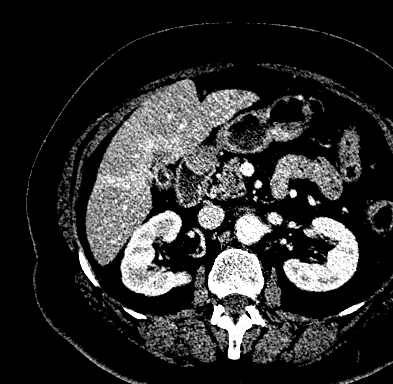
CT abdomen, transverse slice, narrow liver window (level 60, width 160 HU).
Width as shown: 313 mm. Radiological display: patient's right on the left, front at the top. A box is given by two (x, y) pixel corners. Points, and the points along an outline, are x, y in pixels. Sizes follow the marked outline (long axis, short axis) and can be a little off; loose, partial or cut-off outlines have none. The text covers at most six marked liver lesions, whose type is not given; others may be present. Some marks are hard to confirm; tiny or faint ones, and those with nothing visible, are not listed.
- Findings: A hypoattenuating lesion is seen in the liver; it measures about 13 x 12 mm on this slice.
- Appearance: It is hypoattenuating to the liver parenchyma by about 40 HU (50 versus 90 HU).
- Position: Its bounding box is (154, 150)-(169, 164).
- Impression: Hypoattenuating lesion, 1.3 cm, in the liver.